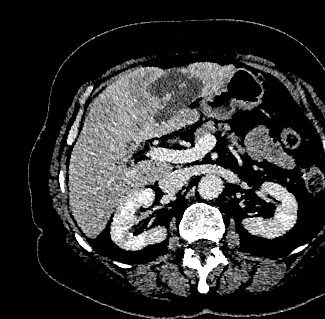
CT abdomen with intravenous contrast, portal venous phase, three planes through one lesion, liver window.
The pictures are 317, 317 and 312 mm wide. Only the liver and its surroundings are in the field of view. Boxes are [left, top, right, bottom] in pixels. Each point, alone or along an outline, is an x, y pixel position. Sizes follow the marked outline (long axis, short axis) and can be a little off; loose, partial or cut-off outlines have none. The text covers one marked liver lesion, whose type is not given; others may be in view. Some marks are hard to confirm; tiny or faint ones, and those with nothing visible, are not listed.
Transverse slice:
A large hypoattenuating lesion is seen mostly in the left hepatic lobe. Position: (172, 93).
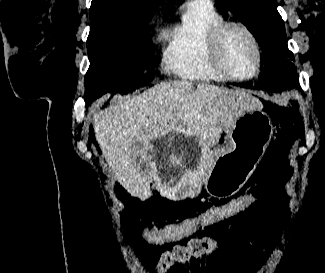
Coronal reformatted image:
7.2 x 5.4 cm. Its bounding box is [129, 131, 201, 186].
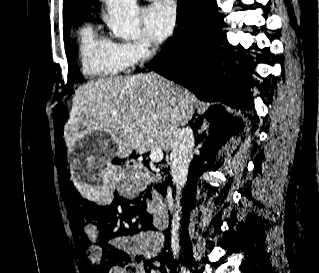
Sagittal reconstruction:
It lies at (93, 152).
Summary: Large hypoattenuating lesion mostly in the left hepatic lobe.